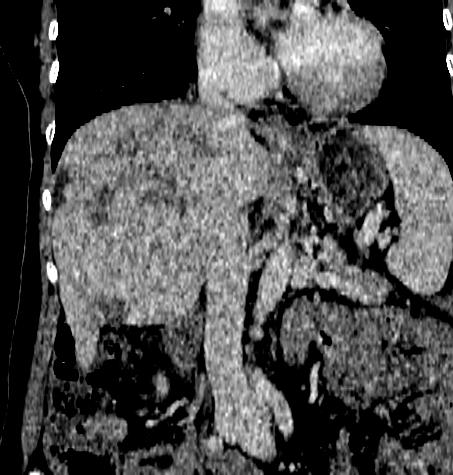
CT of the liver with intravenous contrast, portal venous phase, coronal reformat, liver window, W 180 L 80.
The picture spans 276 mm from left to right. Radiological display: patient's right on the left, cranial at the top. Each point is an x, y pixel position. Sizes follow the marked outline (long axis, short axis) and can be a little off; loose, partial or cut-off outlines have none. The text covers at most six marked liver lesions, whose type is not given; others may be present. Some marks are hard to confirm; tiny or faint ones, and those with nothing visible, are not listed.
Findings: This plane shows five marked areas that join into one lesion outside it. (1a) Hypoattenuating part, mostly in the right hepatic lobe, at (196, 142). (1b) Lobulated hypoattenuating part mostly in the right hepatic lobe, at (158, 188). (1c) Hypoattenuating part in the right hepatic lobe, subcapsular, at (101, 309). (1d) Hypoattenuating part in the right hepatic lobe, at (96, 205). (1e) Hypoattenuating part, in the right liver lobe, at (122, 147). Part 1a is hypoattenuating to the liver parenchyma by about 20 HU (70 versus 90 HU). Its outline is notched, as when neighboring lesions touch.